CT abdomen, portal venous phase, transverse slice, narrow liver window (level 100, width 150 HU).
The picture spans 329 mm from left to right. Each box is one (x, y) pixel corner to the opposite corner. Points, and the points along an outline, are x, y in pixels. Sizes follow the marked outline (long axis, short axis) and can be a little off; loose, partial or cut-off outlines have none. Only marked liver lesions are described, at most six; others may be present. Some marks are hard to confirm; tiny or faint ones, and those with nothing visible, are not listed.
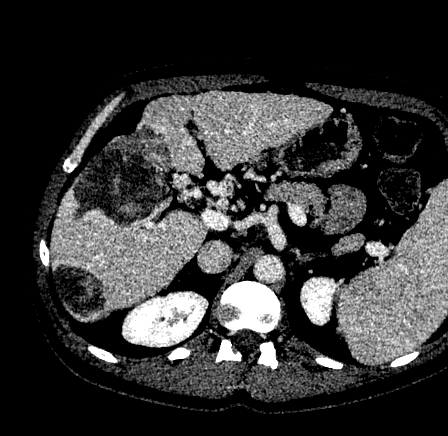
This slice shows two marked liver lesions. (1) 85 by 61 mm hypoattenuating mass mostly in the right hepatic lobe, subcapsular, within (74, 126) to (169, 224). (2) Poorly enhancing, hypoattenuating lesion, 46 by 31 mm, in the right hepatic lobe, toward the back, abutting the liver capsule, within (54, 266) to (104, 316). Lesion 1's attenuation is about 50 HU; the adjacent liver is about 115 HU. It is partially enhancing, ranging from about 25 to 90 HU. It is well defined.